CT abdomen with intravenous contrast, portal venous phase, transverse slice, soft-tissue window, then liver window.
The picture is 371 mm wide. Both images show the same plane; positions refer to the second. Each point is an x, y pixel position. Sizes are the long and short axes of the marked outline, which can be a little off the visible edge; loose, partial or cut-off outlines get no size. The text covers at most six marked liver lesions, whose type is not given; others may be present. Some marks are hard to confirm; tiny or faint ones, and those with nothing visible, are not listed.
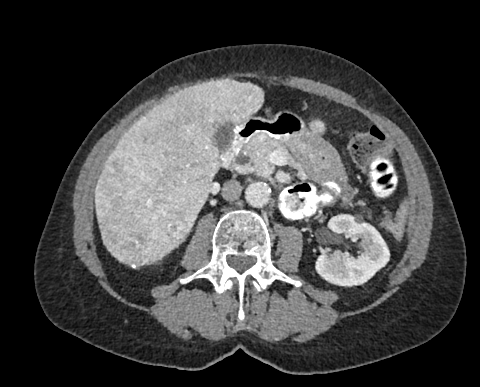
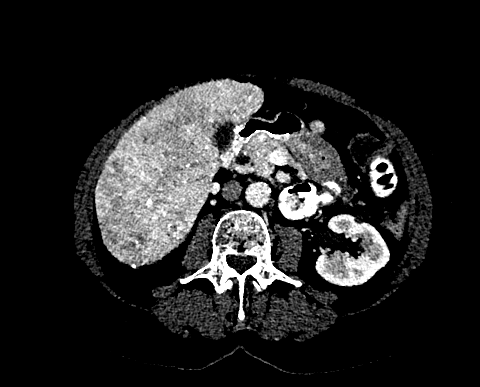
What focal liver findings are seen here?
There are at least four marked areas on this slice; they are parts of at least three liver lesions. (1) Slightly hypoattenuating mass lesion in the liver, at (173, 138). (2a) Faintly hypoattenuating part in the right hepatic lobe, toward the back, at (131, 250). This slice passes near its lower end. (3) Hypoattenuating focal lesion, 11 x 9 mm, in the right liver lobe, at (116, 164). (2b) Hypoattenuating part, in the right hepatic lobe, at (141, 239). This slice passes near its lower end.
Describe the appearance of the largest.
Lesion 1's attenuation is about 115 HU; the adjacent liver is about 125 HU.